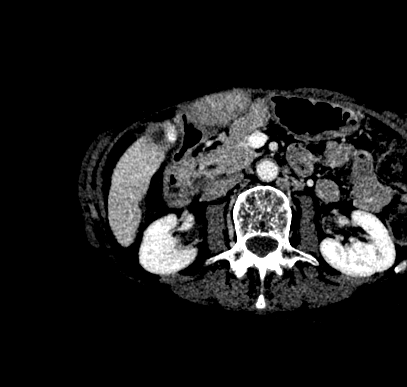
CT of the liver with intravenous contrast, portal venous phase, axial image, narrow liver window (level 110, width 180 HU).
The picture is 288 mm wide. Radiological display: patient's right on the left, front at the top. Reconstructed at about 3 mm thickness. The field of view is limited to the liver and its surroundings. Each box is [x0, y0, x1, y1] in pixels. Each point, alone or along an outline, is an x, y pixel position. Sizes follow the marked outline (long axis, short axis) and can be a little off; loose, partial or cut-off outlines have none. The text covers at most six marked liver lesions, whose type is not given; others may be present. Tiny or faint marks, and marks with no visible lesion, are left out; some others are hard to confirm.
There is a hypoattenuating, poorly enhancing lesion in the right hepatic lobe, toward the front. It is larger on the slices above. It is hypoattenuating to the liver parenchyma by about 70 HU (55 versus 125 HU). Position: (158, 135).